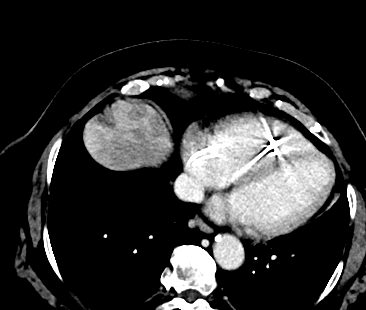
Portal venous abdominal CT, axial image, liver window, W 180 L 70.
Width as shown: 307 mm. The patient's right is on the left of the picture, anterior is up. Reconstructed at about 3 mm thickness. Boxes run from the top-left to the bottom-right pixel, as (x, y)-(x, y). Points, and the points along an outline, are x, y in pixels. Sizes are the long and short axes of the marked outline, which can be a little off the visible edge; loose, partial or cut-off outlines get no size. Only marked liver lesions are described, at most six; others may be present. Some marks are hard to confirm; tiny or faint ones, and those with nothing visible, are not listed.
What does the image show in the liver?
This slice shows a faintly hypoattenuating mass in the liver. This slice passes near its upper end.
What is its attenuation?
Its attenuation is about 80 HU; the adjacent liver is about 90 HU.
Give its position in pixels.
Position: (151, 124).